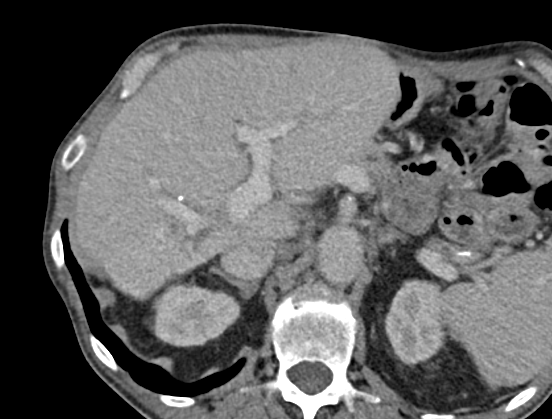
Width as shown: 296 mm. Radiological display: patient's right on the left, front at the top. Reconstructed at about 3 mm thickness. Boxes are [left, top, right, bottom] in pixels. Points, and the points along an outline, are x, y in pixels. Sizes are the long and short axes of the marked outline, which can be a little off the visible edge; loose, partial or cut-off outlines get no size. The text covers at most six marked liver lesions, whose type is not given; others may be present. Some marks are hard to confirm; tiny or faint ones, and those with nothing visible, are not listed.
Liver CT, transverse slice, soft-tissue window, W 360 L 60.
Findings: This slice shows a hypoattenuating lesion in the right lobe, about 4 mm. It is too small to characterize. Position: [171, 225, 176, 232].
Impression: Hypoattenuating lesion in the right lobe, 4 mm on this slice.